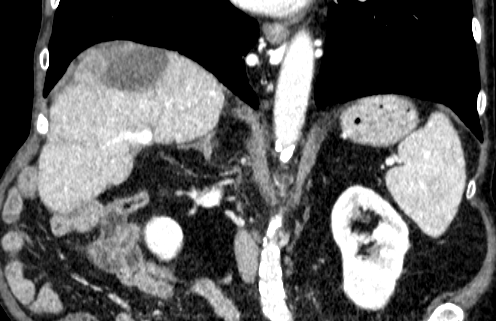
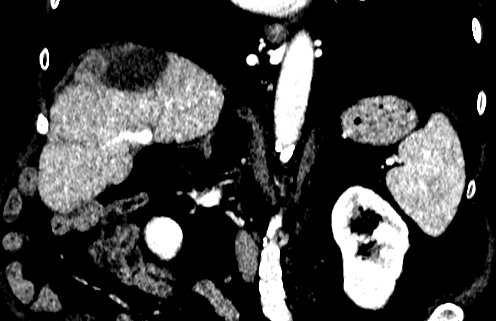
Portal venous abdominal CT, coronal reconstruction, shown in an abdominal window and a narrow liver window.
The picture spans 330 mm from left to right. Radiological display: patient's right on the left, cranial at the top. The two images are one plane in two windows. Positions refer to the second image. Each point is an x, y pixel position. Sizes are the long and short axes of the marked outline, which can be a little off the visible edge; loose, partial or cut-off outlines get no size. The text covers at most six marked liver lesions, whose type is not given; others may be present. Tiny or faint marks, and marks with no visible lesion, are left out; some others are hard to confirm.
There is a large hypoattenuating mass in the right hepatic lobe. It is hypoattenuating to the liver parenchyma by about 95 HU (50 versus 145 HU). It enhances only in part, measuring from about 25 to 105 HU. Position: (133, 69).